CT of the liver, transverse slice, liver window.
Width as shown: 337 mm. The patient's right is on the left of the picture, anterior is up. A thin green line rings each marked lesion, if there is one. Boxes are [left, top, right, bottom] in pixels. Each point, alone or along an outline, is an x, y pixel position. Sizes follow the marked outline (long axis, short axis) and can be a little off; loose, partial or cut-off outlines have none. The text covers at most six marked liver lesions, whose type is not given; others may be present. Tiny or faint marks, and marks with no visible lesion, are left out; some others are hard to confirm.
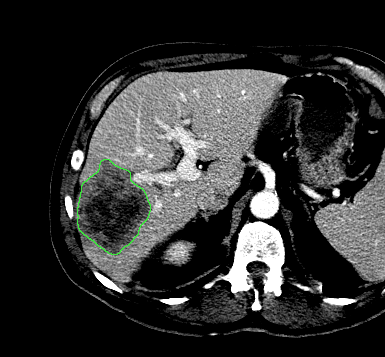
FINDINGS: A hypoattenuating mass lesion is seen in the right hepatic lobe; it measures about 8.3 x 6.3 cm on this slice. It is hypoattenuating to the liver parenchyma by about 55 HU (50 versus 105 HU).
Summary: Hypoattenuating mass lesion in the right hepatic lobe, up to 8.3 cm here.